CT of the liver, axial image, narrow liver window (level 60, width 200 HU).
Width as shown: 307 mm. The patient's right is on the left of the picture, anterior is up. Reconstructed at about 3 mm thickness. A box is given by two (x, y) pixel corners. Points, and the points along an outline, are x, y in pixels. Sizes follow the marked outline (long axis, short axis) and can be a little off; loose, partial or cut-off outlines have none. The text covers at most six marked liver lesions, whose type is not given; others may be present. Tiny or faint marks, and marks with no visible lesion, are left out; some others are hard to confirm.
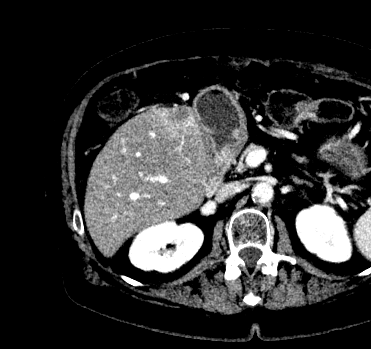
On this image: This slice shows a hypoattenuating lesion in the liver, about 15 x 11 mm. It measures about 60 HU against about 95 HU in the liver around it. It lies within (171, 108)-(187, 121).
Summary: Hypoattenuating lesion in the liver, up to 1.5 cm here.